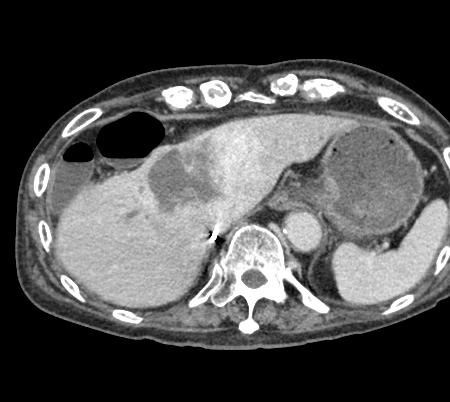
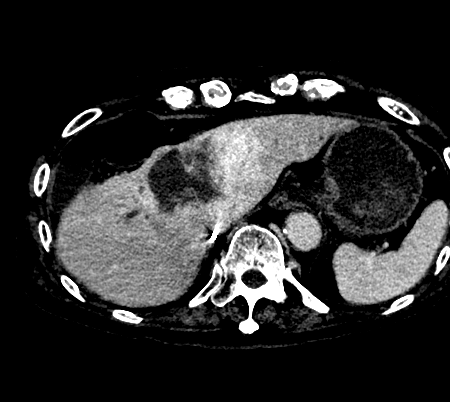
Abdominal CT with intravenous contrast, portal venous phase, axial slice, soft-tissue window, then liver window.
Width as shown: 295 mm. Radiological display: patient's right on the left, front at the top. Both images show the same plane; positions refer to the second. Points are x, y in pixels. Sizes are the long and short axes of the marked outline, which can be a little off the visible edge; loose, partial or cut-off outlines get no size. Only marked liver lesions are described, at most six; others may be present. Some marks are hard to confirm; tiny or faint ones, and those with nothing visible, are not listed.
Findings: A large mass with heterogeneous enhancement is seen in the liver, subcapsular. It enhances only in part, measuring from about 35 to 190 HU. Position: (215, 173).
Impression: Large mass with heterogeneous enhancement in the liver.